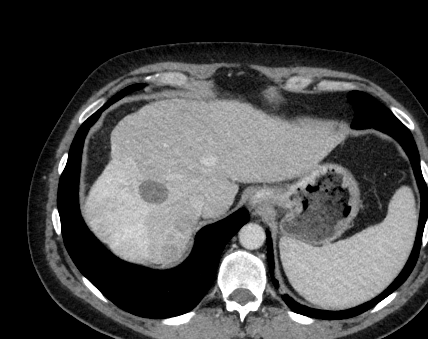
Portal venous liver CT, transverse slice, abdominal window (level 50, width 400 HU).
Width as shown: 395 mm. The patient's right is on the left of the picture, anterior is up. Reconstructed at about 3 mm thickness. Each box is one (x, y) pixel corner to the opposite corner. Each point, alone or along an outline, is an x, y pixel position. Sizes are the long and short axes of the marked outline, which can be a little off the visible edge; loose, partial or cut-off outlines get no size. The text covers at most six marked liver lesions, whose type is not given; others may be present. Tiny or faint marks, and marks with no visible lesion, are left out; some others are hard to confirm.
Description: Three marked liver lesions are seen on this slice. (1) Ovoid hypoattenuating, poorly enhancing lesion, 28 by 21 mm, in the right hepatic lobe, outline 147,180 152,180 161,183 165,186 167,190 167,197 165,200 160,203 153,203 146,201 141,196 139,186 144,181. (2) 19 by 15 mm hypoattenuating lesion in the right liver lobe, toward the back, outline 181,215 188,215 193,220 191,227 183,231 176,229 174,226 175,219. (3) Hypoattenuating focal lesion in the right hepatic lobe, posteriorly, at (169, 249). Lesion 1's attenuation is about 45 HU; the adjacent liver is about 125 HU. Its margin is well defined.
Summary: Multiple liver lesions in the right lobe. All are hypoattenuating to the liver.